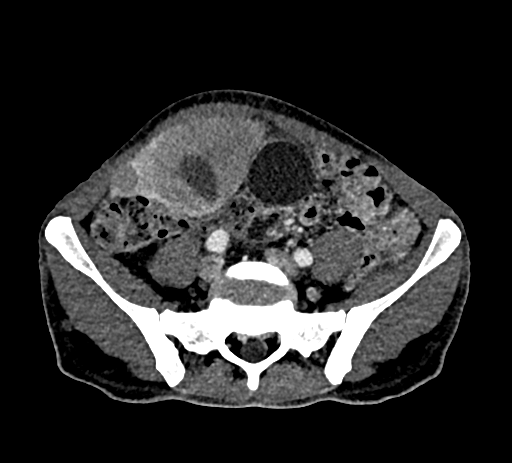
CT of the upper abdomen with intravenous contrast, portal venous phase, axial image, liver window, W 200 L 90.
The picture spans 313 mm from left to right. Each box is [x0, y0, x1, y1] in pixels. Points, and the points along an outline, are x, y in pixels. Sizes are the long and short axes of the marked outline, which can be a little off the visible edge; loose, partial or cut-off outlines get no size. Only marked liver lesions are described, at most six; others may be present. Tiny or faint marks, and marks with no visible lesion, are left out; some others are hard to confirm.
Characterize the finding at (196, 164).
Lesion in the liver, about 74 by 56 mm. It enhances only in part, measuring from about 35 to 95 HU.
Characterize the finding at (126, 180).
Oval hypoattenuating lesion in the right hepatic lobe, about 18 by 14 mm. It measures about 80 HU against about 105 HU in the liver around it.